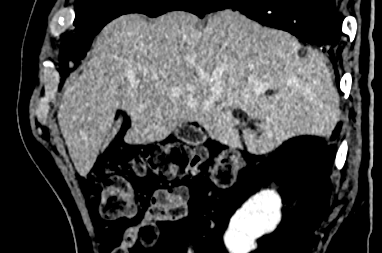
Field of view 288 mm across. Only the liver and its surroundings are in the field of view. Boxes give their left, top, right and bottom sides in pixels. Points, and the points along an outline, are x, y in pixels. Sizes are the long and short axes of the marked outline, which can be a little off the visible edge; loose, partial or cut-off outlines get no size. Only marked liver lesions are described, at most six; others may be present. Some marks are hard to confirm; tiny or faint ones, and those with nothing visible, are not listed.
Portal venous liver CT, sagittal reformatted image, liver window.
Hypoattenuating lesion in the right hepatic lobe, posteriorly, about 9 mm. Outline: (302, 46) (307, 49) (307, 53) (303, 57) (298, 55) (298, 50).